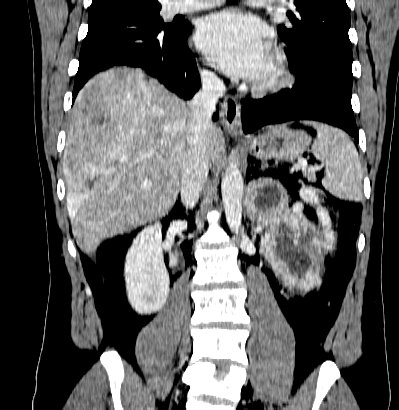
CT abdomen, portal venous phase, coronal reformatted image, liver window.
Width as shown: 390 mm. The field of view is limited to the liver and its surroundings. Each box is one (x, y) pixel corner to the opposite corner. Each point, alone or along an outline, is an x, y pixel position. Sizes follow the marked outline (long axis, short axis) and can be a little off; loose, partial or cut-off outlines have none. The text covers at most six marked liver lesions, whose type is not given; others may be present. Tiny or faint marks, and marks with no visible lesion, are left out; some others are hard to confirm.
{"findings": "A large nearly isoattenuating lesion is seen in the right liver lobe.", "appearance": "Its attenuation is about 80 HU; the adjacent liver is about 85 HU. It could be a cluster of lesions or two adjacent lesions that have merged.", "position": "(107, 117).", "impression": "Large nearly isoattenuating lesion in the right liver lobe on this plane."}